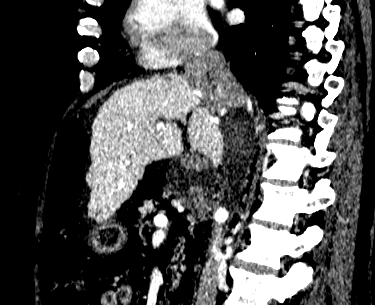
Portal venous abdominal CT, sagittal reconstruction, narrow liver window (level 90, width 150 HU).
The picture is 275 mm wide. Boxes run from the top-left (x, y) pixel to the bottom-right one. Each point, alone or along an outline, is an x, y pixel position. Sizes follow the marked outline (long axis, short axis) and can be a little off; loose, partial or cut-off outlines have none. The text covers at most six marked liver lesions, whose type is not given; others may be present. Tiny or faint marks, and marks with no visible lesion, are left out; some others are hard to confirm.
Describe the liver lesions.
Lobulated hypoattenuating lesion in the liver, subcapsular.
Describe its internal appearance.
Its attenuation is about 85 HU; the adjacent liver is about 105 HU. It may consist of adjoining lesions.
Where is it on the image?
Location on the image: (203, 70).